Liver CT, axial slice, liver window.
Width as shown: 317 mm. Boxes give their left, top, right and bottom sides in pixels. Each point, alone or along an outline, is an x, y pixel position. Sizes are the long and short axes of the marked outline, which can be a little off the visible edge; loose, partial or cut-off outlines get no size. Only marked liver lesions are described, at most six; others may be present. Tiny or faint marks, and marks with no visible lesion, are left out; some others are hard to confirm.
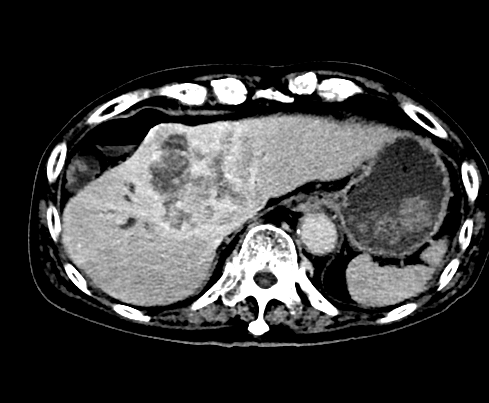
Large hypoattenuating lesion mainly in the right lobe. It is hypoattenuating to the liver parenchyma by about 25 HU (85 versus 110 HU). Its attenuation is heterogeneous, from about 45 to 115 HU. It may consist of adjoining lesions. Position: (188, 180).